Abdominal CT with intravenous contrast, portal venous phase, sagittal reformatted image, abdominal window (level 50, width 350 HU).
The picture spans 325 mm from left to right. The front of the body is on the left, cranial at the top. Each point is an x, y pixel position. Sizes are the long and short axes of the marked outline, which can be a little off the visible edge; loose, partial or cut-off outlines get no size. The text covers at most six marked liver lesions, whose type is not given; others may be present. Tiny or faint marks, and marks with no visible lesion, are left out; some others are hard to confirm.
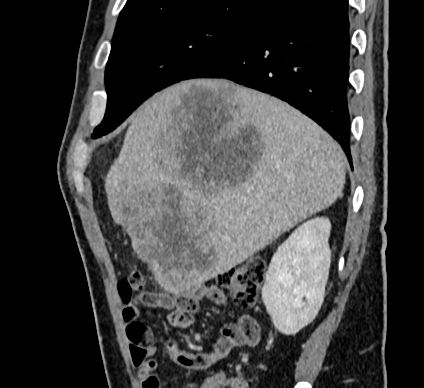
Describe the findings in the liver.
One marked liver lesion appears as two separate parts on this plane. (1a) 8.7 x 8.3 cm hypoattenuating part in the right lobe, at (205, 143). (1b) 9.3 x 6.1 cm oval hypoattenuating part mostly in the right hepatic lobe, at (175, 235).
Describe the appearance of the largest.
Part 1a measures about 35 HU against about 90 HU in the liver around it. It enhances only in part, measuring from about 10 to 75 HU.